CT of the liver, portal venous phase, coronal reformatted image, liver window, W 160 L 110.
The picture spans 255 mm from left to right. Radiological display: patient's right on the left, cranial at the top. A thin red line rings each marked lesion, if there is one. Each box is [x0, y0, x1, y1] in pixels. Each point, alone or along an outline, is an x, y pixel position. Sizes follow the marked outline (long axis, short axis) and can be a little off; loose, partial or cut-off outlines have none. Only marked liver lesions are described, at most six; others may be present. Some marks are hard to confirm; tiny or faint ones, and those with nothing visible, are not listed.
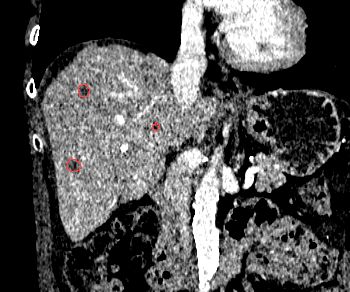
On this image: This plane shows three marked liver lesions. (1) 9 mm hypoattenuating lesion in the right lobe, at (72, 165). (2) 8 mm hypoattenuating lesion in the right hepatic lobe, at (83, 89). (3) Hypoattenuating focal lesion, 5 mm, in the liver, at (155, 127). Lesions 2 and 3 are too small to characterize.
Conclusion: Multiple liver lesions, up to 9 mm here. All are hypoattenuating to the liver.